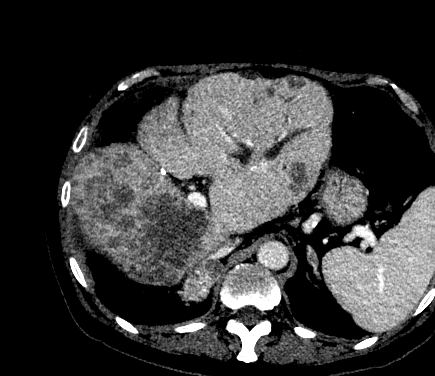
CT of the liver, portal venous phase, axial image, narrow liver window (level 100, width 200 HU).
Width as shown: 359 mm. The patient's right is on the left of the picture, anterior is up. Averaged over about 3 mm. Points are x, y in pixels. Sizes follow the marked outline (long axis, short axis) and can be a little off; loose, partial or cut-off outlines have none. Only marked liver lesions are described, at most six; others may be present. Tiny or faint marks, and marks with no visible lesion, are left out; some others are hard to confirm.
FINDINGS: This slice shows four marked liver lesions. (1) Large lobulated hypoattenuating mass, mainly in the right lobe, at (158, 236). (2) 25 by 17 mm oval hypoattenuating lesion in the left liver lobe, at (297, 171). (3) Hypoattenuating focal lesion, 15 by 12 mm, in the left lobe, abutting the liver capsule, at (295, 82). (4) Hypoattenuating lesion in the left hepatic lobe, at (270, 91). It is larger on the slices above. Lesion 1's attenuation is about 70 HU; the adjacent liver is about 105 HU. It enhances unevenly, from about 40 to 105 HU. It may consist of adjoining lesions.
Conclusion: Four liver lesions in both lobes on this slice. All are hypoattenuating to the liver.